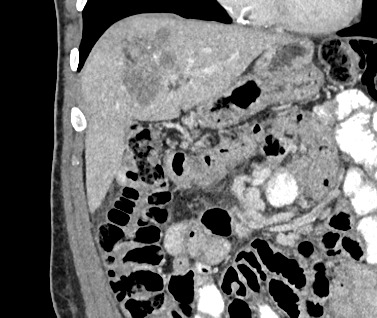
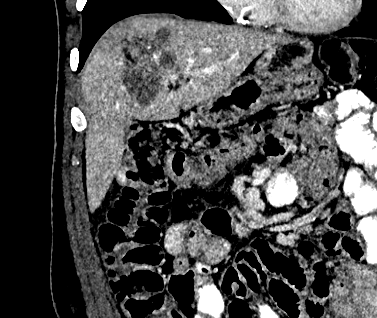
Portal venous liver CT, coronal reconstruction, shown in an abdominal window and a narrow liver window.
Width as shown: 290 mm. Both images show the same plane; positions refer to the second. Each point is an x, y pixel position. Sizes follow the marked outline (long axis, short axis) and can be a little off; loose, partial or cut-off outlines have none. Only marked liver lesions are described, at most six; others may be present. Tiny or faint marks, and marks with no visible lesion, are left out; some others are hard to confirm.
This plane shows a hypoattenuating lesion mostly in the right hepatic lobe, about 61 by 40 mm. It measures about 70 HU against about 115 HU in the liver around it. It shows heterogeneous contrast enhancement, from about 40 to 110 HU.